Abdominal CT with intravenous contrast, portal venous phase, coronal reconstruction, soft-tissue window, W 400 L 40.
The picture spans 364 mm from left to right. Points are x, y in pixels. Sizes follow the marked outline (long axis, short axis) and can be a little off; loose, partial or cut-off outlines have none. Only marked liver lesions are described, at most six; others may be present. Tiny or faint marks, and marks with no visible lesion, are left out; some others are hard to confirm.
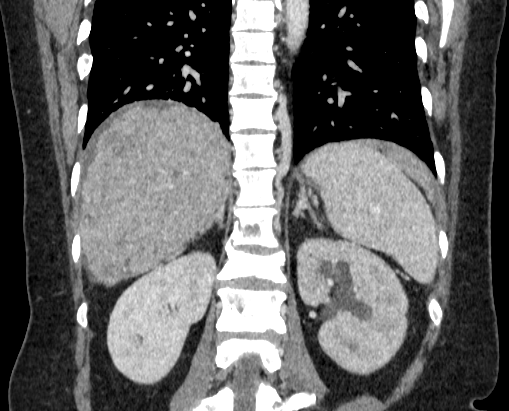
Findings: Three marked liver lesions are seen on this plane. (1) Hypoattenuating focal lesion in the right liver lobe, at (121, 144). (2) Hypoattenuating focal lesion, in the right liver lobe, at (105, 268). (3) Hypoattenuating lesion, 0.5 cm, in the right hepatic lobe, at (176, 173). Lesion 3 is too small to characterize. Lesion 1's attenuation is about 65 HU; the adjacent liver is about 90 HU.
IMPRESSION: Three liver lesions in the right lobe on this plane. All are hypoattenuating to the liver.